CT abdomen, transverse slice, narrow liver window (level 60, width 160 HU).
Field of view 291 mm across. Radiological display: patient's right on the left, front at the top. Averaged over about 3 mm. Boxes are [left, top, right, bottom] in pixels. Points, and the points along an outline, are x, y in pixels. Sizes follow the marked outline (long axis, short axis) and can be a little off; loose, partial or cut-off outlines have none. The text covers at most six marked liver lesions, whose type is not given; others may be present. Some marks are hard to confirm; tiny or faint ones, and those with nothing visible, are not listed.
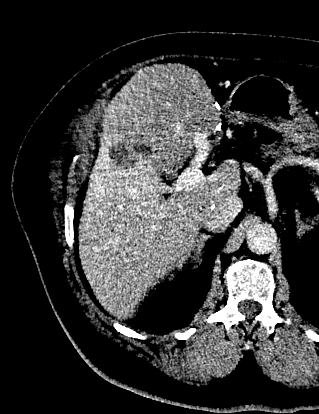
{"findings": "This slice shows an oval hypoattenuating mass lesion in the right lobe. It is larger on the slices above.", "appearance": "It is hypoattenuating to the liver parenchyma by about 45 HU (35 versus 80 HU).", "position": "(125, 155).", "impression": "Oval hypoattenuating mass lesion in the right lobe on this slice."}